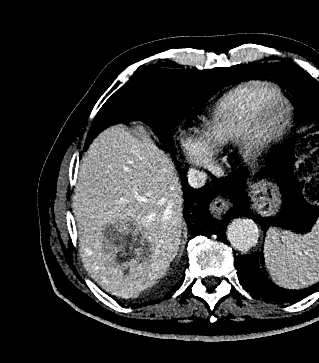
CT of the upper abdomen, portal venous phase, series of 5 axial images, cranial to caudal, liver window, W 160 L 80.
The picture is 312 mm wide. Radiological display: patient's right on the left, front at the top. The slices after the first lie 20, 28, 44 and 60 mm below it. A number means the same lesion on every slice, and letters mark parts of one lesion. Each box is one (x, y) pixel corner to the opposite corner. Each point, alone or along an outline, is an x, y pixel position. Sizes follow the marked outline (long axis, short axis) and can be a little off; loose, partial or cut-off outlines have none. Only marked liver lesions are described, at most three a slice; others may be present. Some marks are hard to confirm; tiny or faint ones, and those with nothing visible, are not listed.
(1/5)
(1) This slice shows a hypoattenuating lesion in the right liver lobe, toward the back, about 55 by 51 mm. Its attenuation is about 70 HU; the adjacent liver is about 105 HU. It lies within (102, 219) to (154, 274).
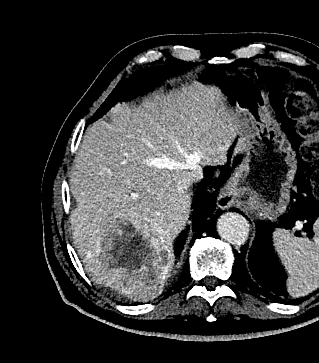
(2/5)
Two marked liver lesions are seen on this slice. (1) Oval hypoattenuating mass lesion, 87 by 66 mm, in the right hepatic lobe, within (100, 215) to (168, 300). (2) Hypoattenuating lesion in the right lobe, at (73, 202). This slice passes near its upper end. Lesion 1's attenuation is about 75 HU; the adjacent liver is about 100 HU. It shows heterogeneous contrast enhancement, from about 40 to 110 HU.
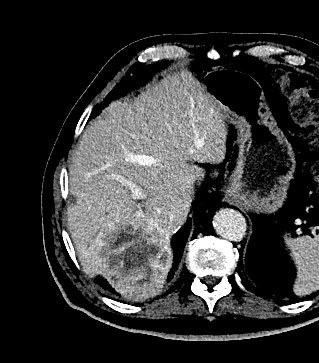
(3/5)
Two focal liver lesions are marked on this slice. (1) 80 by 68 mm hypoattenuating mass in the right lobe, within (101, 221) to (169, 300). (2) Hypoattenuating lesion in the right liver lobe, at (73, 200). Lesion 1 is hypoattenuating to the liver parenchyma by about 25 HU (80 versus 105 HU). It shows heterogeneous contrast enhancement, from about 45 to 110 HU.
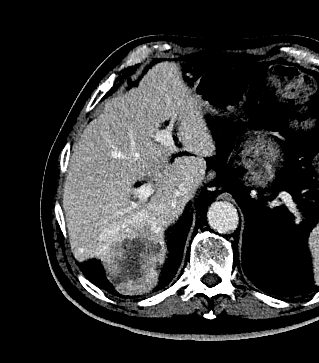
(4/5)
(1) A hypoattenuating lesion is seen in the right hepatic lobe; it measures about 74 by 57 mm on this slice. It is hypoattenuating to the liver parenchyma by about 35 HU (75 versus 110 HU). It shows heterogeneous contrast enhancement, from about 40 to 110 HU. Its bounding box is (105, 220) to (162, 293).
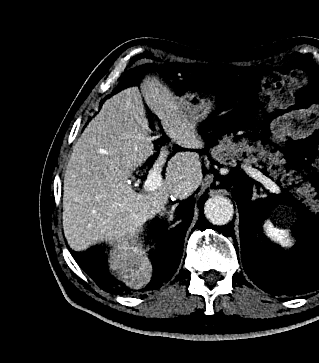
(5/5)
(1) This slice shows a lesion in the right liver lobe, toward the back. It is larger on the slices above. Location on the image: (128, 263).
IMPRESSION: Two liver lesions are marked in the scan in the right lobe.